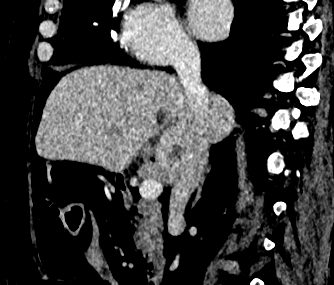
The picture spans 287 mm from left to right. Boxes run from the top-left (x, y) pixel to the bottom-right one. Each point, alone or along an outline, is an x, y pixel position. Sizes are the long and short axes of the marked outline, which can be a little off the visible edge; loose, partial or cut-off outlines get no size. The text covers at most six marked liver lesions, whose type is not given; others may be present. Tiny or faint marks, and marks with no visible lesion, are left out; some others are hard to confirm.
Liver CT, sagittal reformatted image, liver window, W 160 L 90.
Description: This plane shows two marked liver lesions. (1) Hypoattenuating focal lesion, in the liver, at (162, 117). (2) 14 by 13 mm rounded hypoattenuating lesion in the liver, outline 173,145 177,145 183,150 183,153 179,160 173,160 172,158 169,157 170,151. Lesion 1 measures about 55 HU against about 100 HU in the liver around it.
Impression: Multiple liver lesions.